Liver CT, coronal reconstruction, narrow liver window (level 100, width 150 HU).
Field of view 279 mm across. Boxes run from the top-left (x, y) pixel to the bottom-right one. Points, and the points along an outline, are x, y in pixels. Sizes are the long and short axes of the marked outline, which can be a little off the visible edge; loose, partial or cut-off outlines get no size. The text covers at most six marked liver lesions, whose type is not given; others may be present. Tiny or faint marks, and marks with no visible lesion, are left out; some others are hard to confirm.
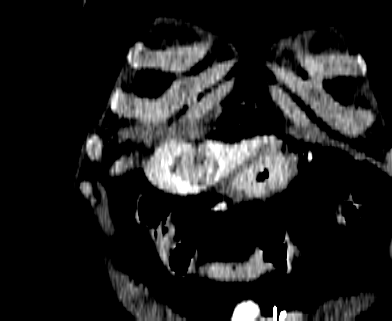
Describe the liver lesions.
There is a round hypoattenuating mass in the left lobe, measuring about 3.4 x 3.4 cm.
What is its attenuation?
Its attenuation is about 125 HU; the adjacent liver is about 145 HU. It is heterogeneous, ranging from about 85 to 150 HU.
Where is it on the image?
Its edge follows 199,143 207,143 207,147 211,148 217,160 218,176 217,180 212,181 212,185 203,185 202,189 193,189 192,185 184,185 183,180 177,180 171,169 175,156 179,156 180,152 185,151 185,148 198,148.